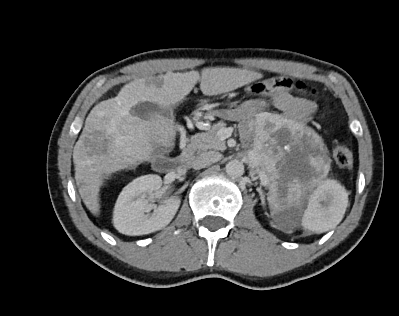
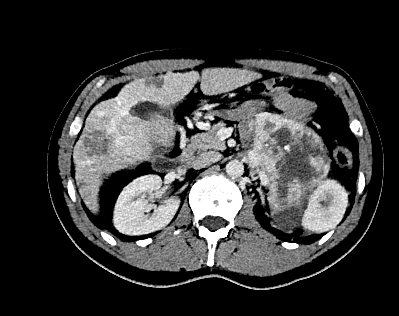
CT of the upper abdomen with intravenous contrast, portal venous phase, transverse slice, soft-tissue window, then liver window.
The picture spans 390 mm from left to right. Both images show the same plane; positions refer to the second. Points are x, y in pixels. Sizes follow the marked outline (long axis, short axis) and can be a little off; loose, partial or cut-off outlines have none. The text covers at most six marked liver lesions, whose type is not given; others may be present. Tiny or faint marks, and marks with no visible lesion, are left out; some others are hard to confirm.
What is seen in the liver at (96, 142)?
Hypoattenuating lesion in the right hepatic lobe, about 35 x 28 mm. It is hypoattenuating to the liver parenchyma by about 30 HU (60 versus 90 HU).
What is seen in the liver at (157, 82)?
Oval poorly enhancing, hypoattenuating lesion in the liver, about 16 x 10 mm. It measures about 50 HU against about 90 HU in the liver around it.